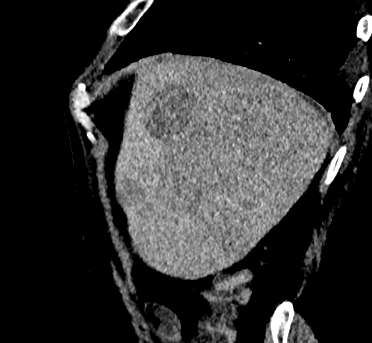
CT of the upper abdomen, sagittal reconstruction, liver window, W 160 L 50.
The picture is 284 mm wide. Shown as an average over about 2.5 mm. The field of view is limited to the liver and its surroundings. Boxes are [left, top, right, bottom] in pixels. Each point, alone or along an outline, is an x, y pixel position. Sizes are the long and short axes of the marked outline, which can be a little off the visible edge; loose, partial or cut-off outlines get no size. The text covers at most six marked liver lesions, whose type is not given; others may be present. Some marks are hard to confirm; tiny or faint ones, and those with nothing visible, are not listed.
Findings: This plane shows two marked liver lesions. (1) Hypoattenuating mass in the right lobe, at (171, 115). (2) Faintly hypoattenuating focal lesion in the right lobe, at (132, 192). Lesion 1 is hypoattenuating to the liver parenchyma by about 20 HU (40 versus 60 HU).
IMPRESSION: Two liver lesions in the right lobe on this plane.